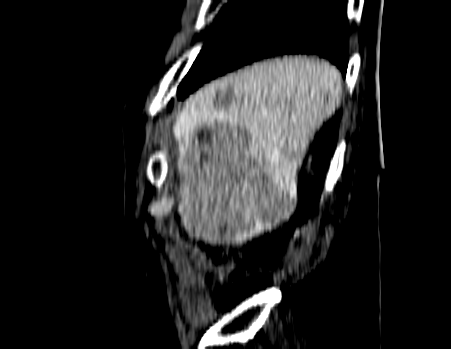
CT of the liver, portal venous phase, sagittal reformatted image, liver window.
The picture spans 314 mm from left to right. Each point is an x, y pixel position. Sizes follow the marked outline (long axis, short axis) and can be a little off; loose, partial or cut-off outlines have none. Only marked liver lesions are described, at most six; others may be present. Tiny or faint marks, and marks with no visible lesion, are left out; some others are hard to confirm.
On this image: At least two marked liver lesions are seen on this plane. (1) Hypoattenuating mass lesion, 89 x 71 mm, in the right hepatic lobe, at (230, 194). (2) 19 x 15 mm hypoattenuating lesion in the right lobe, at (225, 96). Lesion 1 is hypoattenuating to the liver parenchyma by about 25 HU (80 versus 105 HU).
Conclusion: Multiple liver lesions in the right lobe, up to 8.9 cm here.